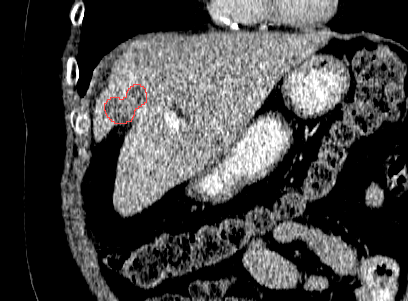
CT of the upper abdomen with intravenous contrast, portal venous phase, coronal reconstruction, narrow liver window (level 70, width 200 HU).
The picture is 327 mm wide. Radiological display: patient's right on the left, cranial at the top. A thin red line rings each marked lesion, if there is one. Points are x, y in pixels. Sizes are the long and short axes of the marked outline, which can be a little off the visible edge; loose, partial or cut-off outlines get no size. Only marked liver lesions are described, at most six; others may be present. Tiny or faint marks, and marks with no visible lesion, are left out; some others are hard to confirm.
Description: This plane shows a lobulated hypoattenuating lesion in the right lobe, about 36 x 23 mm overall. Its attenuation is about 70 HU; the adjacent liver is about 100 HU. It is partially enhancing, ranging from about 35 to 100 HU. It could be a cluster of lesions or two adjacent lesions that have merged.
Impression: Lobulated hypoattenuating lesion, 3.6 cm, in the right lobe.